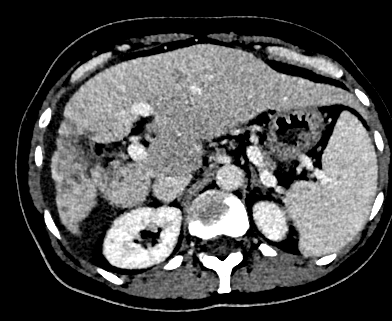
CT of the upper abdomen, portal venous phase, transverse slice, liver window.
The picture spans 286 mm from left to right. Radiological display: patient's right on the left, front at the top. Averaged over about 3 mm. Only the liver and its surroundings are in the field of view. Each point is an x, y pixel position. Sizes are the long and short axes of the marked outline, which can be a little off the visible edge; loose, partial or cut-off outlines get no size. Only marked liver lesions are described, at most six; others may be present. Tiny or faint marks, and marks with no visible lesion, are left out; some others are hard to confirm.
Findings: A lobulated hypoattenuating mass lesion is seen in the right lobe. It measures about 80 HU against about 100 HU in the liver around it. Its outline is notched, as when neighboring lesions touch. It lies at (72, 164).
Summary: Lobulated hypoattenuating mass lesion in the right lobe.